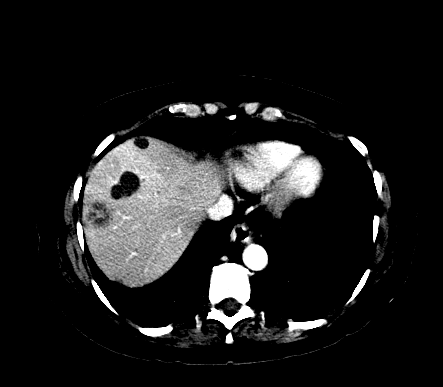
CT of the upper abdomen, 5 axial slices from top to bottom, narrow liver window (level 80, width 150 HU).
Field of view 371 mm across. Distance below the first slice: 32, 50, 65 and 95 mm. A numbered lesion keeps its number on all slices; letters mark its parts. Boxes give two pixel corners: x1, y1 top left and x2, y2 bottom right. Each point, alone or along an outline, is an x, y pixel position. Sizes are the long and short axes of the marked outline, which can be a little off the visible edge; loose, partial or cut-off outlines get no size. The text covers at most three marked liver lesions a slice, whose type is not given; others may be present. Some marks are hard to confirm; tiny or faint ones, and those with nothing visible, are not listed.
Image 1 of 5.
At least three marked liver lesions are seen on this slice. (1) 27 by 19 mm ovoid hypoattenuating focal lesion in the right liver lobe, within x1=111 y1=172 x2=139 y2=198. (2) 23 by 20 mm hypoattenuating focal lesion in the right hepatic lobe, within x1=87 y1=202 x2=111 y2=226. (3) Rounded hypoattenuating focal lesion, 12 by 11 mm, in the liver, within x1=134 y1=135 x2=148 y2=148. Lesion 1's attenuation is about 5 HU; the adjacent liver is about 115 HU. It is well defined.
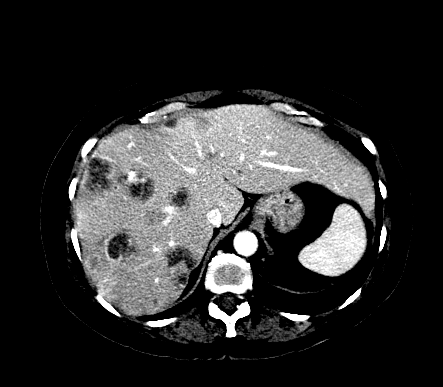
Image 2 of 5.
At least six marked liver lesions are seen on this slice. (4) Large hypoattenuating mass mostly in the right hepatic lobe, at (98, 177). (5) 32 by 24 mm ovoid hypoattenuating lesion in the liver, abutting the liver capsule, within x1=166 y1=247 x2=196 y2=283. (6) Round hypoattenuating lesion in the right hepatic lobe, at (121, 245). This slice passes near its upper end. Lesion 4 measures about 50 HU against about 100 HU in the liver around it. Its attenuation is heterogeneous, from about 20 to 95 HU.
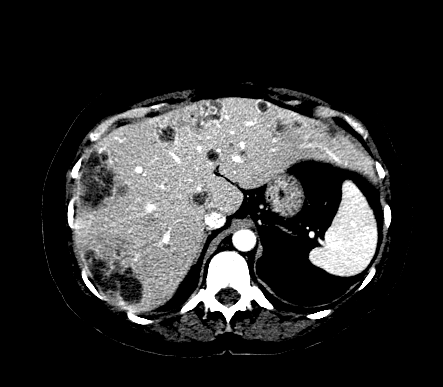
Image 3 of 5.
There are ten marked areas on this slice; they are parts of seven liver lesions. (6) 61 by 38 mm hypoattenuating mass in the right liver lobe, within x1=84 y1=246 x2=141 y2=302. (4) Hypoattenuating lesion, 50 by 42 mm, in the right liver lobe, within x1=78 y1=151 x2=127 y2=209. (7) Hypoattenuating lesion, in the left lobe, at (211, 108). Lesion 6's attenuation is about 30 HU; the adjacent liver is about 95 HU. It is heterogeneous, ranging from about 5 to 90 HU.
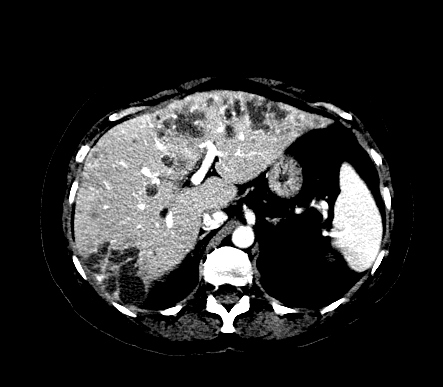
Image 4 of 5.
This slice shows at least eight marked areas, which belong to at least five liver lesions. (6) Hypoattenuating mass, 62 by 46 mm, in the right lobe, within x1=81 y1=242 x2=144 y2=305. (8a) Large lobulated hypoattenuating part in the left hepatic lobe, subcapsular, at (268, 115). (8b) Hypoattenuating part, 44 by 33 mm, mostly in the left hepatic lobe, within x1=157 y1=102 x2=205 y2=141. Lesion 6 measures about 35 HU against about 95 HU in the liver around it. Its attenuation is heterogeneous, from about 5 to 90 HU.
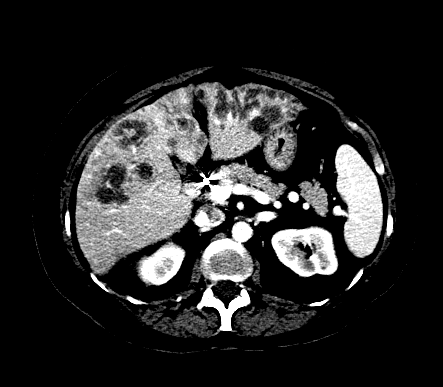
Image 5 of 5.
One marked liver lesion appears as four separate parts on this slice. (8a) Hypoattenuating part, 93 by 43 mm, in the left lobe, within x1=190 y1=82 x2=298 y2=135. (8b) Large lobulated hypoattenuating part in the right hepatic lobe, at (111, 186). (8c) Hypoattenuating part, in the liver, at (180, 116). Part 8a measures about 60 HU against about 105 HU in the liver around it. It is heterogeneous, ranging from about 20 to 115 HU.
Impression: The scan holds more than 15 marked liver lesions in both lobes.